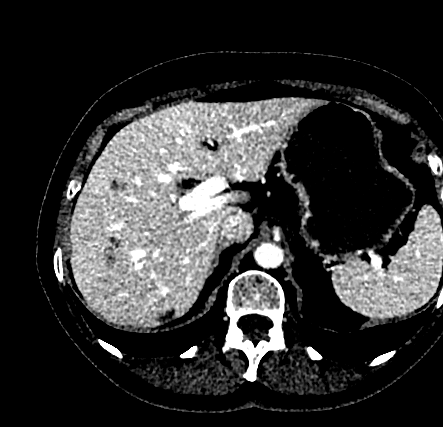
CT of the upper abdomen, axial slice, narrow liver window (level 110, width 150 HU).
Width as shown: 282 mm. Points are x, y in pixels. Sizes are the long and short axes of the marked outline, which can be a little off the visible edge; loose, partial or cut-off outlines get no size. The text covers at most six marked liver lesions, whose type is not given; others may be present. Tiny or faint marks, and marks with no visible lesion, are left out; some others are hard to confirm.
On this image: This slice shows four marked areas, which belong to three liver lesions. (1) 11 by 7 mm ovoid hypoattenuating lesion in the right hepatic lobe, posteriorly, subcapsular, at (168, 316). (2) Hypoattenuating lesion, 9 by 7 mm, in the right lobe, at (116, 184). (3a) Hypoattenuating part in the right liver lobe, at (111, 258). It is larger on the slices below. (3b) Hypoattenuating part, in the right lobe, at (113, 241). It is larger on the slices below. Lesion 1 measures about 40 HU against about 130 HU in the liver around it. It is well circumscribed.
Conclusion: Multiple liver lesions in the right lobe, up to 1.1 cm here. All are hypoattenuating to the liver.